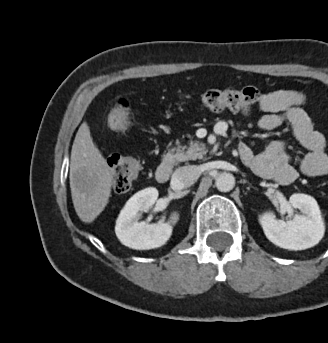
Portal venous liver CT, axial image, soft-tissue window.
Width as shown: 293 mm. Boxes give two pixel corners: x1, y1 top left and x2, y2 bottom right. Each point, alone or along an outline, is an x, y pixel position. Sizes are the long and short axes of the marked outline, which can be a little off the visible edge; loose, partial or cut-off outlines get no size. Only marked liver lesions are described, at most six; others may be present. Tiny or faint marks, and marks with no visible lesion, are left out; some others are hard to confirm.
Findings: There is a rounded hypoattenuating lesion in the right lobe, measuring about 26 by 24 mm. It measures about 55 HU against about 75 HU in the liver around it. Its outline runs through 81,167 85,167 93,171 98,178 98,183 95,190 89,195 80,193 72,184 72,173.
Impression: Rounded hypoattenuating lesion in the right lobe, 2.6 cm on this slice.